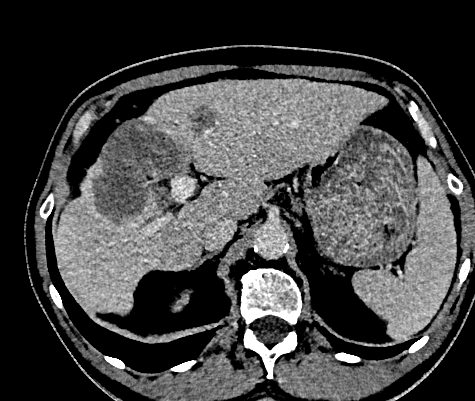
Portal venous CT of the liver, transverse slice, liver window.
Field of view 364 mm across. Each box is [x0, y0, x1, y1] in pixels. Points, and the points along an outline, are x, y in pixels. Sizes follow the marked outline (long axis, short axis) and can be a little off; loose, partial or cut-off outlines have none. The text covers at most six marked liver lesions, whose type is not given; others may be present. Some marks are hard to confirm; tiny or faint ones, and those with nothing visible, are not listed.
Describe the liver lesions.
This slice shows two marked areas that join into one lesion outside it. (1a) 81 by 55 mm hypoattenuating, poorly enhancing part mostly in the right hepatic lobe, within [92, 121, 186, 220]. (1b) Hypoattenuating, poorly enhancing part, 22 by 19 mm, in the liver, within [190, 106, 214, 133].
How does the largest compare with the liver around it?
Part 1a measures about 45 HU against about 90 HU in the liver around it.